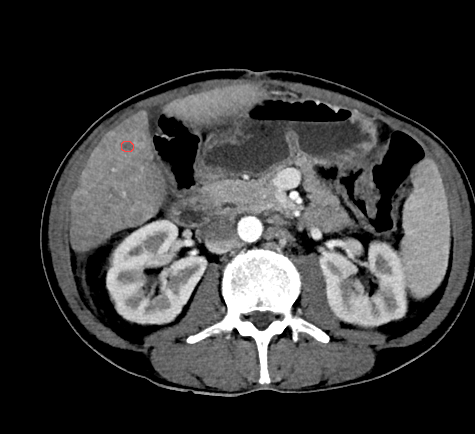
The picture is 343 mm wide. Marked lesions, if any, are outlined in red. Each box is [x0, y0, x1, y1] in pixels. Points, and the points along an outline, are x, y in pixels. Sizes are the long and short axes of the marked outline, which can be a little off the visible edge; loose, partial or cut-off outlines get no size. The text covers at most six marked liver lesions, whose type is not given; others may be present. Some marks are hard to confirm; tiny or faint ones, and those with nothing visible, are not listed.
Abdominal CT, axial slice, liver window, W 200 L 70.
There is a hypoattenuating lesion in the right hepatic lobe, measuring about 0.8 cm.